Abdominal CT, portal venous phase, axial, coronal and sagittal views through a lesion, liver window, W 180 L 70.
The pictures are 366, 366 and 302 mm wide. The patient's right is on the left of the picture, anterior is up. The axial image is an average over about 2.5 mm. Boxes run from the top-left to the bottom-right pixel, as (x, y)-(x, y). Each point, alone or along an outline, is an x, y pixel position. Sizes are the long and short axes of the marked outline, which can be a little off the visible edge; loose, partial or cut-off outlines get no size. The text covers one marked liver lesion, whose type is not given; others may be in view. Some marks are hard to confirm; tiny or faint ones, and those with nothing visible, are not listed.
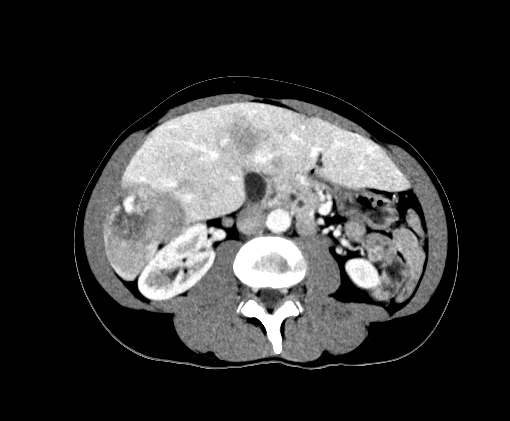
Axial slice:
An oval heterogeneously enhancing lesion is seen in the right lobe; it measures about 58 by 43 mm on this slice. Its values run from about 50 to 115 HU. Location on the image: (106, 184)-(186, 242).
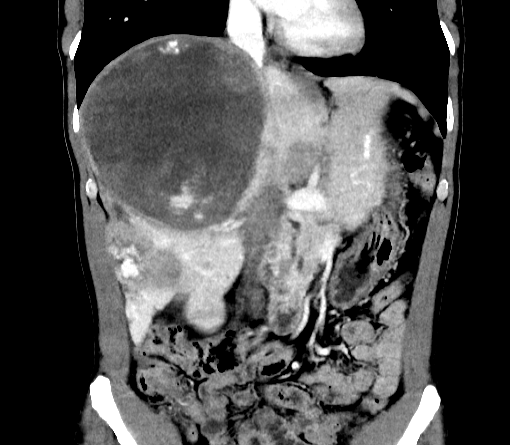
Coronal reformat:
58 by 42 mm. It lies within (110, 230)-(181, 297).
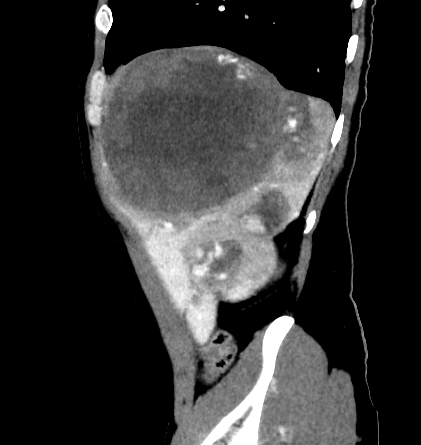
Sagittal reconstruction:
56 by 44 mm overall. Its bounding box is (182, 229)-(242, 305).
IMPRESSION: The lesion has a longest axial diameter of 58 mm over all slices, spans 55 mm from top to bottom and holds about 58 mL.